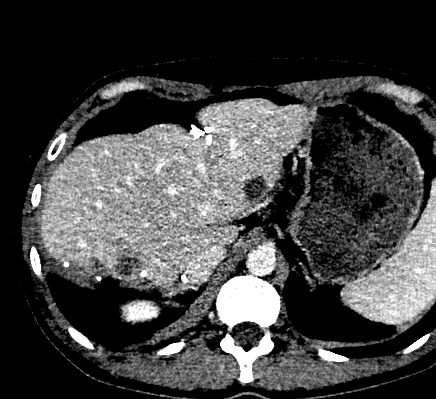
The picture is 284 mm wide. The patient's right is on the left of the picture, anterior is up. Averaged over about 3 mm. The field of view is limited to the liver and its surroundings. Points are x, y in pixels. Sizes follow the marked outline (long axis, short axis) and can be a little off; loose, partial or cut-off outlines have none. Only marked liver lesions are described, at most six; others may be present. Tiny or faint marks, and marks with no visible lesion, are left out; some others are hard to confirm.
Portal venous CT of the liver, axial image, narrow liver window (level 90, width 160 HU).
This slice shows three marked areas, which belong to two liver lesions. (1a) Hypoattenuating, poorly enhancing part in the right hepatic lobe, posteriorly, at (126, 262). It is larger on the slices above. (2) Round hypoattenuating focal lesion, 17 by 15 mm, in the liver, at (254, 189). (1b) Hypoattenuating part in the right hepatic lobe, toward the back, at (97, 266). It is larger on the slices above. Part 1a's attenuation is about 60 HU; the adjacent liver is about 110 HU.